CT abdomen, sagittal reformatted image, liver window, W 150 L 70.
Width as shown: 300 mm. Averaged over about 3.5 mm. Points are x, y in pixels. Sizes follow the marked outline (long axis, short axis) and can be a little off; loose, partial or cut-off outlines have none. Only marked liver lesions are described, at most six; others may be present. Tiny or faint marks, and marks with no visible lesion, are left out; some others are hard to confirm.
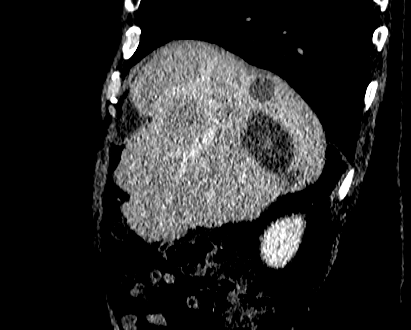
This plane shows three marked liver lesions. (1) Hypoattenuating mass, 6.1 x 3.3 cm, in the right hepatic lobe, at (271, 146). (2) Round hypoattenuating lesion, 2.0 x 1.8 cm, in the right hepatic lobe, toward the back, at (261, 89). (3) Faintly hypoattenuating lesion in the right hepatic lobe, at (185, 111). Lesion 1 is hypoattenuating to the liver parenchyma by about 50 HU (30 versus 80 HU).